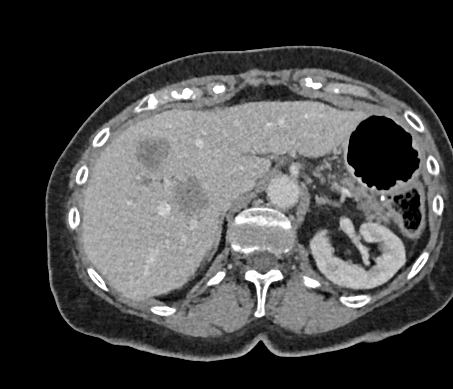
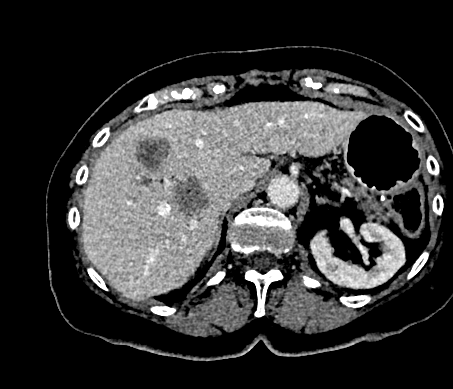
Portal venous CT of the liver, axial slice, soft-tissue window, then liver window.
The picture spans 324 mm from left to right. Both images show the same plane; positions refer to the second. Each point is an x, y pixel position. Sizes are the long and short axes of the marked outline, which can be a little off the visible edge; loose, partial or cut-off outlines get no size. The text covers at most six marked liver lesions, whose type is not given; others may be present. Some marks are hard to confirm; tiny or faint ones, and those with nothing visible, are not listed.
{"findings": "This slice shows two marked liver lesions. (1) Rounded hypoattenuating lesion, 2.8 x 2.6 cm, in the right hepatic lobe, at (189, 197). (2) Rounded hypoattenuating, poorly enhancing lesion, 2.8 x 2.7 cm, in the right liver lobe, at (150, 153).", "appearance": "Lesion 1's attenuation is about 60 HU; the adjacent liver is about 105 HU.", "impression": "Multiple liver lesions in the right lobe, up to 2.8 cm here."}